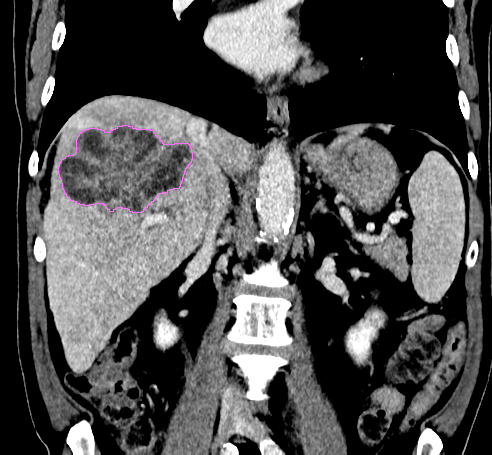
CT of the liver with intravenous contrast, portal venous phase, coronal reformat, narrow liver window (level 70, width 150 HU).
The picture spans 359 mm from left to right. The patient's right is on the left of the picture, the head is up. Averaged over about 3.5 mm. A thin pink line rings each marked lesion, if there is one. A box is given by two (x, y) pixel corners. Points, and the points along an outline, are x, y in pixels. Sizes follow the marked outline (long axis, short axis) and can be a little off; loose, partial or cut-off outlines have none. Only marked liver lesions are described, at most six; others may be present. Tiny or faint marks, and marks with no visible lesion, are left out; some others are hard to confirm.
A hypoattenuating, poorly enhancing lesion is seen in the right liver lobe; it measures about 98 by 64 mm on this plane. It measures about 50 HU against about 90 HU in the liver around it.